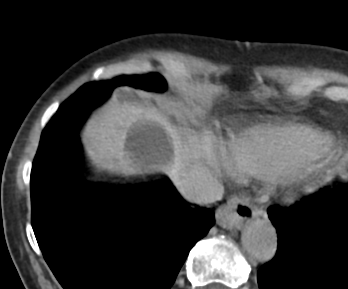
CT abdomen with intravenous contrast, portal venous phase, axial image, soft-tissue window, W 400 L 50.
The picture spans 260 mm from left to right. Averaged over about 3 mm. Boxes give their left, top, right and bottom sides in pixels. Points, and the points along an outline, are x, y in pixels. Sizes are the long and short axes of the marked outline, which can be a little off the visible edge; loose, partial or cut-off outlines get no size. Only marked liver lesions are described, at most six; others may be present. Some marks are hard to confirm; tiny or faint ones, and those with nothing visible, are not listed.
This slice shows a hypoattenuating lesion in the liver, about 4.0 x 3.4 cm. It measures about 20 HU against about 90 HU in the liver around it. It is well circumscribed. Outline: (139, 120) (156, 122) (161, 125) (169, 135) (172, 145) (172, 156) (167, 163) (141, 164) (132, 159) (127, 153) (125, 149) (125, 142) (128, 130) (133, 123).